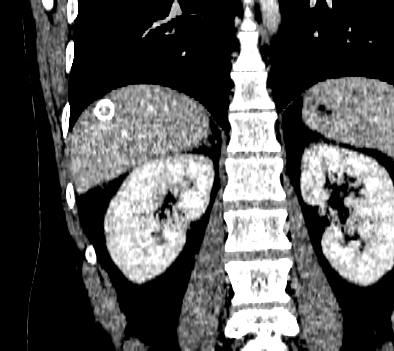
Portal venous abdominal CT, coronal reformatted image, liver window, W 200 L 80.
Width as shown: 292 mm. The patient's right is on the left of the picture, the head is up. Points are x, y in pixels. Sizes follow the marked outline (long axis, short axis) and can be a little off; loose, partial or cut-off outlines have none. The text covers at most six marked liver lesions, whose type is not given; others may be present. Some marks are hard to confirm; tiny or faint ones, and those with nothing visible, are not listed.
A round hyperattenuating lesion is seen in the right hepatic lobe, subcapsular; it measures about 16 x 14 mm on this plane. Its attenuation is about 180 HU; the adjacent liver is about 95 HU. A markedly hyperattenuating focus of over 300 HU lies within it.